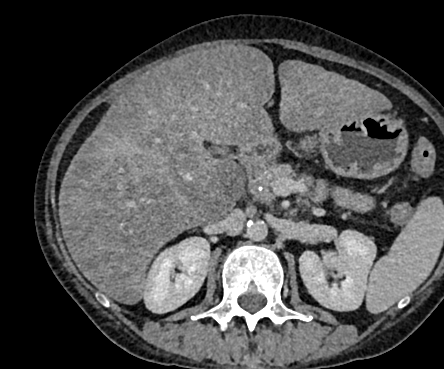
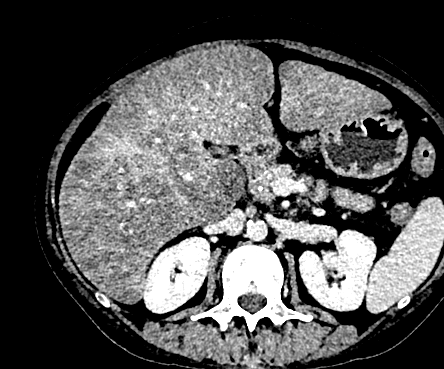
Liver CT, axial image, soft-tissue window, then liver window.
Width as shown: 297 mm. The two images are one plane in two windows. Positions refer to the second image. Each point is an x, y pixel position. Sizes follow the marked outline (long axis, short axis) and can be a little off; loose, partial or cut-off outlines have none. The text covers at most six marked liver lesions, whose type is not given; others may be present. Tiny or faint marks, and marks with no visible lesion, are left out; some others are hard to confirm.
On this image: One marked liver lesion appears as at least three separate parts on this slice. (1a) Mildly hypoattenuating part in the right lobe, toward the back, at (94, 263). (1b) Hypoattenuating part, in the liver, at (132, 113). (1c) Hypoattenuating part in the liver, at (183, 150). Part 1a measures about 40 HU against about 50 HU in the liver around it. Its outline is notched, as when neighboring lesions touch.